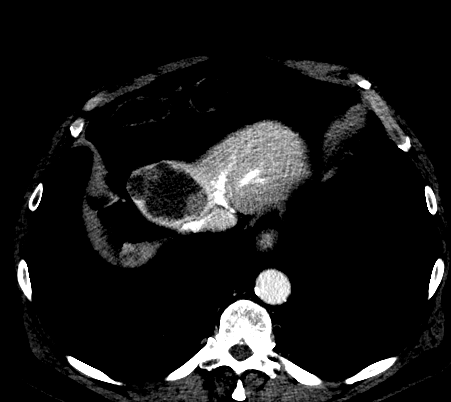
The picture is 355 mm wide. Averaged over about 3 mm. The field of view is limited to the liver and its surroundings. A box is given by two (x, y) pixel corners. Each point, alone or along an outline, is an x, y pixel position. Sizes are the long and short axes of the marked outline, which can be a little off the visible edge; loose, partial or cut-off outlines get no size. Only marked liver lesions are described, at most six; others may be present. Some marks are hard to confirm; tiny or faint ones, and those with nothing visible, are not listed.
Portal venous liver CT, axial slice, liver window, W 160 L 110.
Findings: Hypoattenuating lesion in the liver, about 64 by 44 mm. Its attenuation is about 40 HU; the adjacent liver is about 130 HU. It enhances only in part. Its outline runs through (162, 163) (166, 163) (175, 169) (187, 173) (200, 186) (206, 196) (206, 202) (199, 214) (185, 216) (180, 219) (172, 220) (154, 217) (145, 210) (142, 202) (130, 192) (128, 188) (128, 182) (133, 175) (151, 169).
Conclusion: Hypoattenuating lesion in the liver, up to 6.4 cm here.